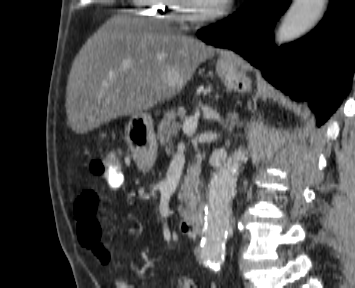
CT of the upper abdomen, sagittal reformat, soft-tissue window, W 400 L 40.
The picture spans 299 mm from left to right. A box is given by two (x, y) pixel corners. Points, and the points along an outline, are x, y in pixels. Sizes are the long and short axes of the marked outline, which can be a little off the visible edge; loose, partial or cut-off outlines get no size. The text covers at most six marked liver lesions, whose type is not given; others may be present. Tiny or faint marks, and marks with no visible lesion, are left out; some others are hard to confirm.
Description: This plane shows a round lesion in the left lobe, about 1.7 x 1.6 cm. Position: (165, 68)-(182, 85).
Summary: Round lesion in the left lobe, up to 1.7 cm here.